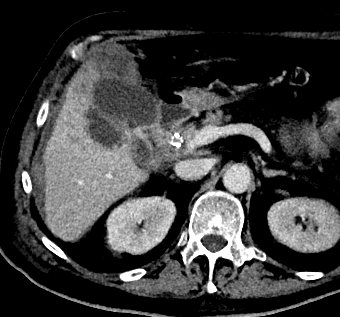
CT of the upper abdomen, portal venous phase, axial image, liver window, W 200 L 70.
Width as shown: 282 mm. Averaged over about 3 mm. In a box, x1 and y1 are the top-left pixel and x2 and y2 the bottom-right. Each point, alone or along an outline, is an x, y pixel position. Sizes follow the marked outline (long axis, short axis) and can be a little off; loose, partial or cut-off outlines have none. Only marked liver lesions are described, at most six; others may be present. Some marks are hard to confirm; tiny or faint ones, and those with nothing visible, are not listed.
One marked liver lesion appears as at least three separate parts on this slice. (1a) Hypoattenuating, poorly enhancing part, 47 by 30 mm, in the liver, abutting the liver capsule, within x1=91 y1=44 x2=142 y2=84. (1b) Hypoattenuating part, 43 by 23 mm overall, in the right hepatic lobe, outline 88,108 94,115 100,118 110,122 124,124 134,128 128,132 126,141 120,146 113,148 104,147 93,141 88,136 86,131 87,121 84,114. (1c) Hypoattenuating, poorly enhancing part, in the right lobe, at (141, 149). Part 1a is hypoattenuating to the liver parenchyma by about 55 HU (35 versus 90 HU).